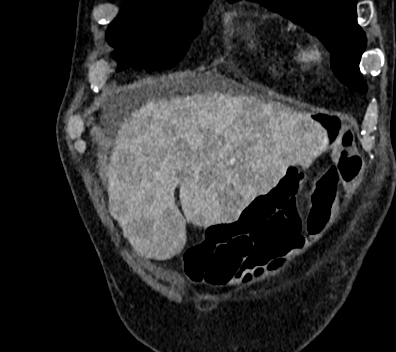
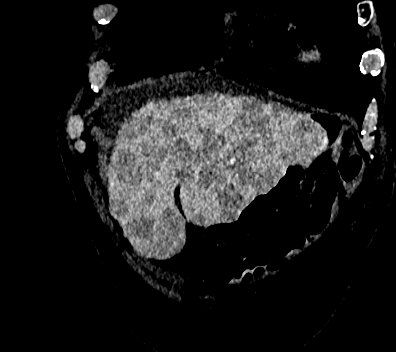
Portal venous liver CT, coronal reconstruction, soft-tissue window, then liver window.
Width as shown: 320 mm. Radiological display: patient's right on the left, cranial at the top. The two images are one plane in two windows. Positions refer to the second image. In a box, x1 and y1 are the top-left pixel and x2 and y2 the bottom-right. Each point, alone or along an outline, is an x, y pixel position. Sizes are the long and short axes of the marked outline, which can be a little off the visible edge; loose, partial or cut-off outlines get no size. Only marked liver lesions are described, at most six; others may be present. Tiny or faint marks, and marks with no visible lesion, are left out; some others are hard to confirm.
{"findings": "This plane shows at least four marked areas, which belong to at least two liver lesions. (1a) Large hypoattenuating part mostly in the left hepatic lobe, at (230, 172). (1b) Large hypoattenuating part, in the liver, at (149, 231). (2) 11 by 10 mm poorly enhancing, hypoattenuating lesion in the left hepatic lobe, within x1=297 y1=120 x2=310 y2=131. (1c) 9 mm hypoattenuating part in the left lobe, abutting the liver capsule, within x1=194 y1=214 x2=204 y2=224.", "appearance": "Part 1a's attenuation is about 75 HU; the adjacent liver is about 95 HU. It may consist of adjoining lesions.", "impression": "Multiple liver lesions. All are hypoattenuating to the liver."}